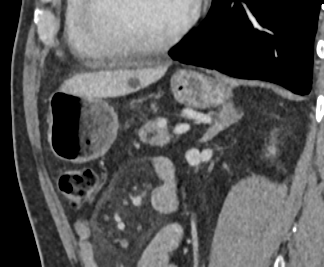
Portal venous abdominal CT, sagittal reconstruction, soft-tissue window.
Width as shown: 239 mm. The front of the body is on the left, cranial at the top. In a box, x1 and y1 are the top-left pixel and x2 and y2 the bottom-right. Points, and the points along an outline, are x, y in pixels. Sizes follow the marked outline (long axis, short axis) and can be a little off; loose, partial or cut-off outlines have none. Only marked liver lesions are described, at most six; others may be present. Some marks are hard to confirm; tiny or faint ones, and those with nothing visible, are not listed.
{"findings": "Round hypoattenuating lesion in the left lobe, about 10 by 8 mm.", "appearance": "Its attenuation is about 0 HU; the adjacent liver is about 105 HU. Its margin is well defined.", "position": "130,77 137,77 139,80 138,86 129,86 127,80.", "impression": "Round hypoattenuating lesion, 1.0 cm, in the left lobe."}